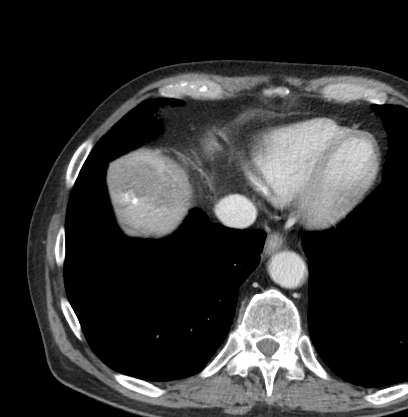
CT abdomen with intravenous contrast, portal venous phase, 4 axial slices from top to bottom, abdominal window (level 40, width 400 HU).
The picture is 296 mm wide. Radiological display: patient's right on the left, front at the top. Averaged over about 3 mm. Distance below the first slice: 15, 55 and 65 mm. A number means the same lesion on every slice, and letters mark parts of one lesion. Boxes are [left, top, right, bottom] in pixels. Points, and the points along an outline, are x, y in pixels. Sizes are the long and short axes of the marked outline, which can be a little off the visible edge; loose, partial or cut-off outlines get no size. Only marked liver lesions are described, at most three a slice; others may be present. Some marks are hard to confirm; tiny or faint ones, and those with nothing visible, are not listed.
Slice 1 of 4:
(1) Hypoattenuating mass mainly in the right lobe, about 54 by 24 mm. It is hypoattenuating to the liver parenchyma by about 25 HU (70 versus 95 HU). Position: [113, 164, 186, 206].
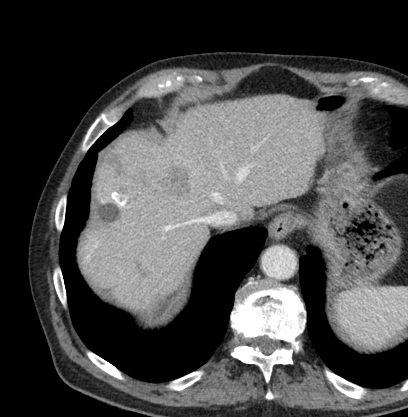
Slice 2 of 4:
This slice shows at least two marked liver lesions. (1) Hypoattenuating lesion, 24 by 22 mm, in the liver, within [159, 165, 189, 196]. (2) 20 by 16 mm hypoattenuating lesion in the right hepatic lobe, within [94, 203, 119, 222]. Lesion 1 is hypoattenuating to the liver parenchyma by about 30 HU (75 versus 105 HU).
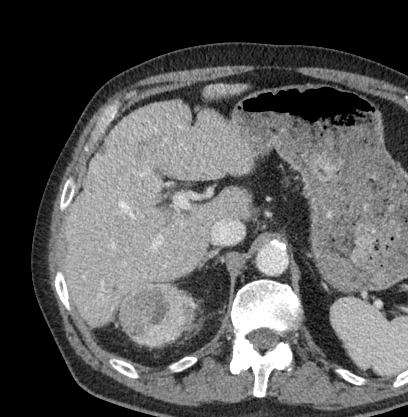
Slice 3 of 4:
(3) A hypoattenuating focal lesion is seen in the liver. This slice passes near its upper end. Position: (145, 145).
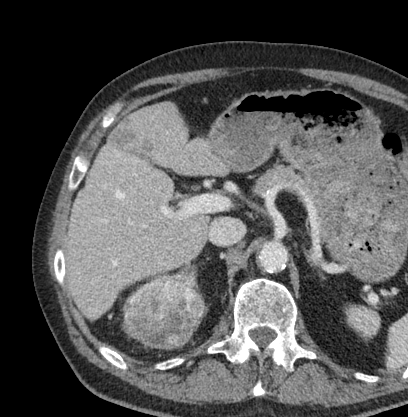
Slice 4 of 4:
Two marked liver lesions are seen on this slice. (4) Hypoattenuating lesion, in the right lobe, anteriorly, at (127, 137). (3) Hypoattenuating lesion, 9 mm, in the liver, within [141, 141, 152, 152]. Lesion 4 is hypoattenuating to the liver parenchyma by about 35 HU (60 versus 95 HU).
Summary: These slices show four marked liver lesions. The largest has a longest axial diameter of 61 mm over all slices, spans 49 mm from top to bottom and holds about 25 mL.